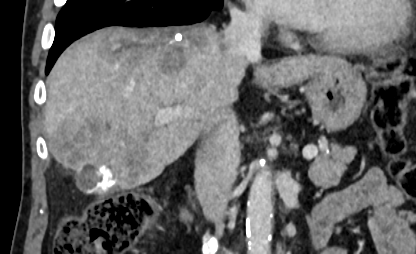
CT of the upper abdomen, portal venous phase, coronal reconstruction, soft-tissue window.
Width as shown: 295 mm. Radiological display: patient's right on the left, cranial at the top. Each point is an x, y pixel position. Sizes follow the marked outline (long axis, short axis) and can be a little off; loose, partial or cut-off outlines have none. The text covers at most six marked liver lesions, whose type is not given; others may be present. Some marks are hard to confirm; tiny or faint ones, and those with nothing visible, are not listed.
On this image: Two focal liver lesions are marked on this plane. (1) Large hypoattenuating lesion, in the right liver lobe, at (95, 147). (2) 7.7 x 3.4 cm hypoattenuating lesion in the liver, subcapsular, at (160, 48). Lesion 1 is hypoattenuating to the liver parenchyma by about 25 HU (80 versus 105 HU). Its attenuation is heterogeneous, from about 40 to 110 HU. A markedly hyperattenuating focus of over 300 HU lies within it.
IMPRESSION: Two liver lesions on this plane.